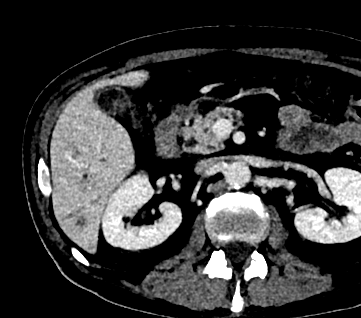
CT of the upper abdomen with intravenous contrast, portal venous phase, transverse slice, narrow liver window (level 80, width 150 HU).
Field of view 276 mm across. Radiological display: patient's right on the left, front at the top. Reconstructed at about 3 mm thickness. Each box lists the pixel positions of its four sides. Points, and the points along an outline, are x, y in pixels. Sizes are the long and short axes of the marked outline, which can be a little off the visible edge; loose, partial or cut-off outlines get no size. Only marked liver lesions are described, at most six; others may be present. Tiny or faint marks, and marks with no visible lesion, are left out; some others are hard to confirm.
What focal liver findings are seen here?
There is a hypoattenuating lesion in the right liver lobe, posteriorly, measuring about 9 mm.
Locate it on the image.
Outline: (79, 216) (85, 219) (85, 224) (81, 227) (75, 224) (75, 219).